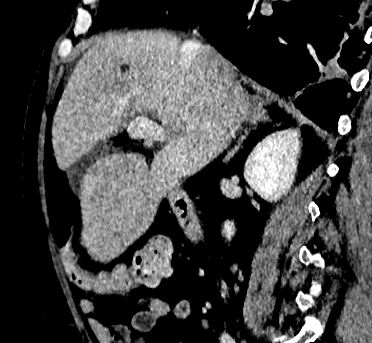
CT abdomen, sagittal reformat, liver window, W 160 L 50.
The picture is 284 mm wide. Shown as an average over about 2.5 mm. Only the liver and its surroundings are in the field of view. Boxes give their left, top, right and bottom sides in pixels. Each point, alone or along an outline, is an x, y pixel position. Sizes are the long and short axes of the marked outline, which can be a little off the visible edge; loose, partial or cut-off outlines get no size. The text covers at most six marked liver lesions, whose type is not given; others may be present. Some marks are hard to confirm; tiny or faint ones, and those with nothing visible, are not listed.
Findings: A hypoattenuating focal lesion is seen in the left liver lobe; it measures about 7 mm on this plane. At this size it is too small to characterize. Position: left=120, top=64, right=129, bottom=71.
Conclusion: Hypoattenuating focal lesion in the left liver lobe, 7 mm on this plane.